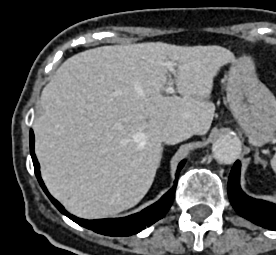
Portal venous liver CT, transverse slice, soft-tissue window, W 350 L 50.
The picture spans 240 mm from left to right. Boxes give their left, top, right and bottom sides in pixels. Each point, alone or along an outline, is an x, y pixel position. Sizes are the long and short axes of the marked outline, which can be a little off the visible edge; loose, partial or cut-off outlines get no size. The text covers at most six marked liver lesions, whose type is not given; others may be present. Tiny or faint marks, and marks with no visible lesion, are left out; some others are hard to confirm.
A hypoattenuating lesion is seen in the liver; it measures about 4 mm on this slice. It is too small to characterize. Outline: (146, 118) (149, 118) (149, 120) (146, 121) (145, 119).